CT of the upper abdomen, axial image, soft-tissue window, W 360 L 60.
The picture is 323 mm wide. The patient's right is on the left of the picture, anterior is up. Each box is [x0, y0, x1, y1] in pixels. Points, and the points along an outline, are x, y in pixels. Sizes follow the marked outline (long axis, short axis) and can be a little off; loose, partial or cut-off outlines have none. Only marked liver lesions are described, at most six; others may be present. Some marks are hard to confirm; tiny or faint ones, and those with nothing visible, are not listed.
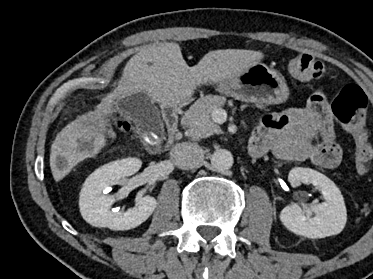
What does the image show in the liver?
Three marked liver lesions are seen on this slice. (1) Hypoattenuating lesion in the right liver lobe, abutting the liver capsule, at (89, 129). It is larger on the slices above. (2) 13 by 12 mm rounded hypoattenuating lesion in the right hepatic lobe, outline 58,155 65,157 67,160 68,164 63,169 58,169 55,166 55,158. (3) 4 mm hypoattenuating lesion in the liver, outline 149,62 152,62 152,65 149,65 148,64. At this size, lesion 3 is too small to characterize.
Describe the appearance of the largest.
Lesion 1's attenuation is about 60 HU; the adjacent liver is about 85 HU.